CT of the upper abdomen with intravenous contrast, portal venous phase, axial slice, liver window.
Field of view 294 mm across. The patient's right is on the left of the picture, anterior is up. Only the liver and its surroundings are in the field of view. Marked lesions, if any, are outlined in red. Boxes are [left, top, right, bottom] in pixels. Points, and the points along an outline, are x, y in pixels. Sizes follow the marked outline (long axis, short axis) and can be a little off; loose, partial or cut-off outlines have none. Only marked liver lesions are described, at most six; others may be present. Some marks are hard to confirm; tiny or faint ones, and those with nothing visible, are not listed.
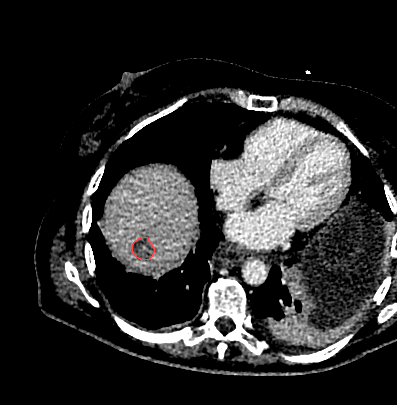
{"findings": "Round poorly enhancing, hypoattenuating focal lesion in the right lobe, about 1.6 x 1.4 cm.", "appearance": "Its attenuation is about 50 HU; the adjacent liver is about 85 HU.", "impression": "Round poorly enhancing, hypoattenuating focal lesion in the right lobe, 1.6 cm on this slice."}